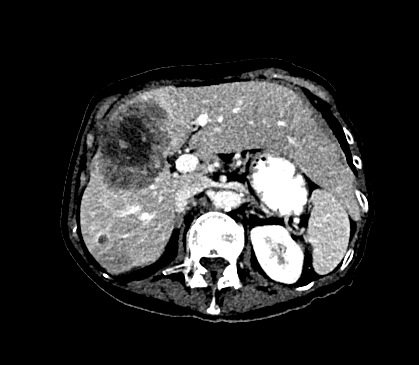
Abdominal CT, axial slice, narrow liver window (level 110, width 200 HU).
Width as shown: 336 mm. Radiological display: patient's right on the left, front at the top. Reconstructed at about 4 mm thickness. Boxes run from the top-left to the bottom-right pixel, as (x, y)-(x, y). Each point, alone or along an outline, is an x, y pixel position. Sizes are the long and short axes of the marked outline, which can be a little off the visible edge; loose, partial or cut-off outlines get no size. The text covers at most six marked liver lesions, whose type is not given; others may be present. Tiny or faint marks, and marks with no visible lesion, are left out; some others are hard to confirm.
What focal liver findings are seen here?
This slice shows three marked areas, which belong to two liver lesions. (1) Ovoid hypoattenuating lesion, 79 x 56 mm, mostly in the right hepatic lobe, within (98, 100)-(170, 189). (2a) Hypoattenuating part in the right lobe, posteriorly, at (122, 259). It is larger on the slices above. (2b) Hypoattenuating part, in the right lobe, toward the back, at (102, 239). It is larger on the slices above.
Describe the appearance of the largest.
Lesion 1 is hypoattenuating to the liver parenchyma by about 70 HU (70 versus 140 HU). Its attenuation is heterogeneous, from about 30 to 105 HU. Its margin is well defined.